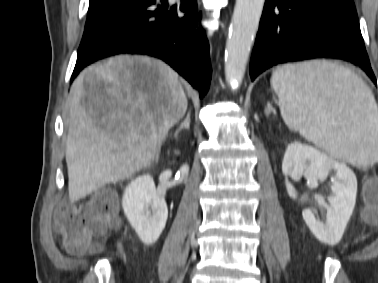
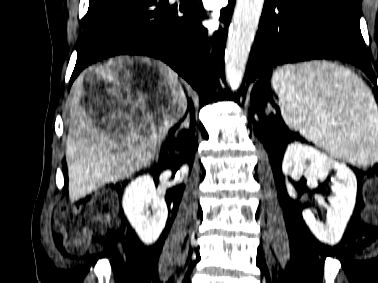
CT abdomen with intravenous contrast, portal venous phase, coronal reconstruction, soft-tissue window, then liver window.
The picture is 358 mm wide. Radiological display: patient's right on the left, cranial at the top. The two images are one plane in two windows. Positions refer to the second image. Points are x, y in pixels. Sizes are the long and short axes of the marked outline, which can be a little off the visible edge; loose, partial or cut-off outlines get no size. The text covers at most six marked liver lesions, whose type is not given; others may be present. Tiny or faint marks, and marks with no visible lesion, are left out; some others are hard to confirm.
On this image: There is a hypoattenuating lesion in the right liver lobe, abutting the liver capsule, measuring about 10.2 x 9.2 cm. Its attenuation is about 55 HU; the adjacent liver is about 95 HU. It is partially enhancing, ranging from about 25 to 85 HU.
Impression: Hypoattenuating lesion in the right liver lobe, 10.2 cm on this plane.